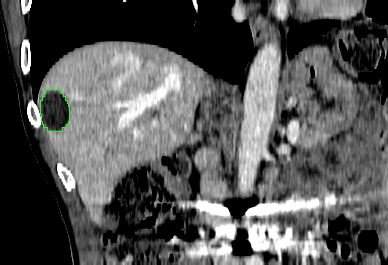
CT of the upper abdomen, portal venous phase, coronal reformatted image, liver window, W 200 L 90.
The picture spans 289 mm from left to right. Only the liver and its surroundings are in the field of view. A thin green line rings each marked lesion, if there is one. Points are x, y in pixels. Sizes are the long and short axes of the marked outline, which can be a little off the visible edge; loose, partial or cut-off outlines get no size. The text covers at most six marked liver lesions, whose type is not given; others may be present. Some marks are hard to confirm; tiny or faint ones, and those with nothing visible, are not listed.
An oval hypoattenuating lesion is seen in the right hepatic lobe; it measures about 3.2 x 2.1 cm on this plane. It is hypoattenuating to the liver parenchyma by about 95 HU (20 versus 115 HU). It is well defined.